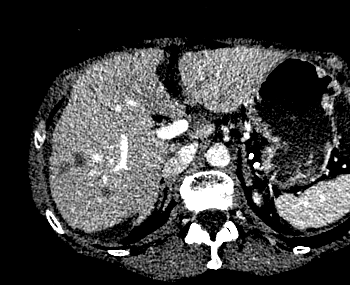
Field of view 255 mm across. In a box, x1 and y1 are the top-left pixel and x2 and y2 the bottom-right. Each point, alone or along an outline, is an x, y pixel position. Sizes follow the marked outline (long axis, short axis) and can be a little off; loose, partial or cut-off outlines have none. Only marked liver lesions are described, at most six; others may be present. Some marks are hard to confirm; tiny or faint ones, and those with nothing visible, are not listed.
CT abdomen, portal venous phase, axial slice, narrow liver window (level 110, width 160 HU).
Three marked liver lesions are seen on this slice. (1) Rounded hypoattenuating lesion, 10 x 9 mm, in the right liver lobe, within x1=74 y1=154 x2=85 y2=165. (2) 9 mm hypoattenuating lesion in the right hepatic lobe, within x1=58 y1=163 x2=69 y2=172. (3) Hypoattenuating lesion, 8 mm, in the right hepatic lobe, toward the back, within x1=102 y1=188 x2=111 y2=196. At this size, lesion 3 is too small to characterize. Lesion 1's attenuation is about 70 HU; the adjacent liver is about 120 HU.